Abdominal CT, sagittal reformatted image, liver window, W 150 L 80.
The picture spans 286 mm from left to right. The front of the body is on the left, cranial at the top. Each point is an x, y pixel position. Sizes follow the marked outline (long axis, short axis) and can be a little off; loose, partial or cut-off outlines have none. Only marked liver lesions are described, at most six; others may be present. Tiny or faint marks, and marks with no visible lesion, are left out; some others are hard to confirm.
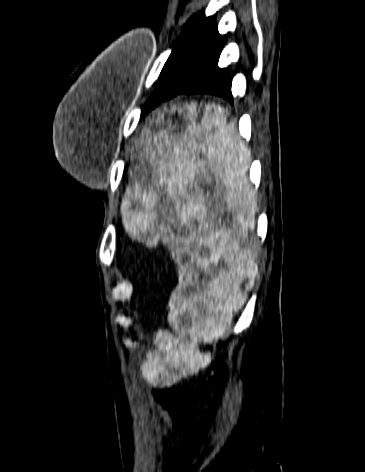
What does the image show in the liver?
This plane shows at least four marked areas, which belong to at least three liver lesions. (1a) Large hypoattenuating part, in the right hepatic lobe, at (162, 217). (2) Oval hypoattenuating lesion, 22 by 16 mm, in the right hepatic lobe, at (178, 124). (1b) Hypoattenuating part in the right liver lobe, at (199, 155). (3) Hypoattenuating focal lesion, in the right lobe, posteriorly, at (246, 281).
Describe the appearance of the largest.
Part 1a measures about 75 HU against about 95 HU in the liver around it. Its outline is notched, as when neighboring lesions touch.